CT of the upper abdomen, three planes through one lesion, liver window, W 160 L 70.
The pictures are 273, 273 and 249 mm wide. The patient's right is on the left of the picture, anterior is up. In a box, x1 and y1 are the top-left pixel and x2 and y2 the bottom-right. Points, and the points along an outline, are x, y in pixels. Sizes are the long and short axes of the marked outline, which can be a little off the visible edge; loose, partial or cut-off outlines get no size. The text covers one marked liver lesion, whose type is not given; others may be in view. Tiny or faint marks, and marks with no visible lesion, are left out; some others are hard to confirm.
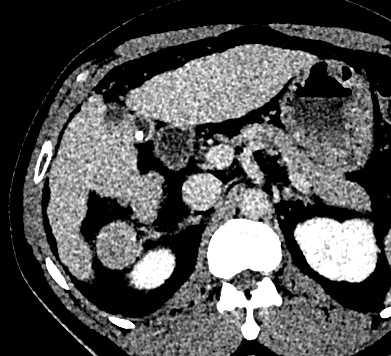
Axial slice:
A mildly hypoattenuating mass is seen in the right hepatic lobe, posteriorly; it measures about 34 by 30 mm on this slice. It measures about 80 HU against about 95 HU in the liver around it. Location on the image: x1=96 y1=221 x2=136 y2=267.
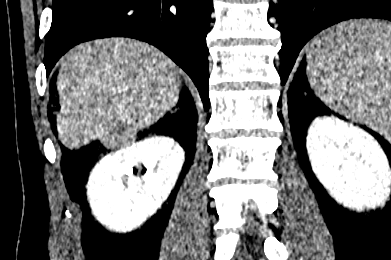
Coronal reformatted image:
26 by 20 mm. It lies within x1=101 y1=122 x2=133 y2=148.
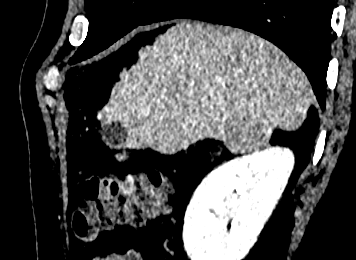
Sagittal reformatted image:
It lies at (251, 136).
Summary: Mildly hypoattenuating mass in the right hepatic lobe.